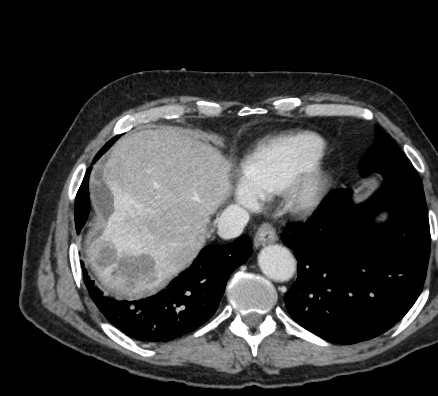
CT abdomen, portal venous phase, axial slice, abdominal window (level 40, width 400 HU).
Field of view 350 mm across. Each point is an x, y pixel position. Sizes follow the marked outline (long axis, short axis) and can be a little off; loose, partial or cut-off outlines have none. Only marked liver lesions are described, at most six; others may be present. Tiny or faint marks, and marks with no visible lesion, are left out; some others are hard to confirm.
FINDINGS: This slice shows a lobulated poorly enhancing, hypoattenuating mass lesion in the right liver lobe, toward the back, about 5.4 x 3.0 cm overall. It is hypoattenuating to the liver parenchyma by about 60 HU (55 versus 115 HU). It could be a cluster of lesions or two adjacent lesions that have merged.
Summary: Lobulated poorly enhancing, hypoattenuating mass lesion, 5.4 cm, in the right liver lobe.